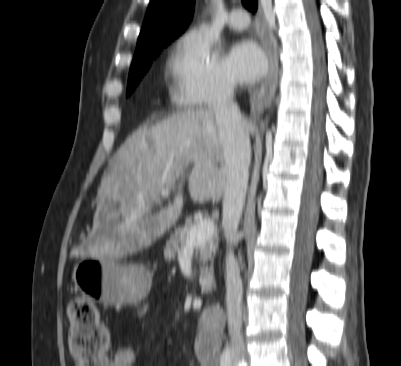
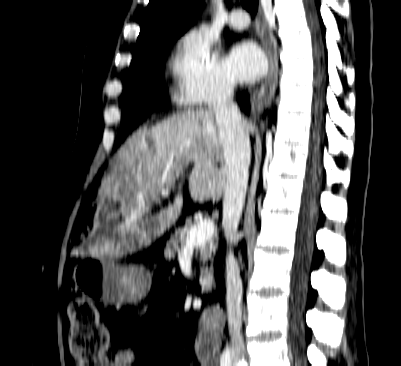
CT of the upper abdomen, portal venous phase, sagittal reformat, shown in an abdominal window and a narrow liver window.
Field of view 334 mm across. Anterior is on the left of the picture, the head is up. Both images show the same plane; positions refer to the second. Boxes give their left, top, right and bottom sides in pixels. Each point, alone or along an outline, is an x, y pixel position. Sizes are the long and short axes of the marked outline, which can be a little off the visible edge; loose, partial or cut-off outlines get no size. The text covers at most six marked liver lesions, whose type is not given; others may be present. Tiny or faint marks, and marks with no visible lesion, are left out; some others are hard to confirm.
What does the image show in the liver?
This plane shows a large hypoattenuating lesion in the left lobe.
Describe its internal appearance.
Its attenuation is about 45 HU; the adjacent liver is about 75 HU. It could be a cluster of lesions or two adjacent lesions that have merged.
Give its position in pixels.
Location on the image: (110, 220).